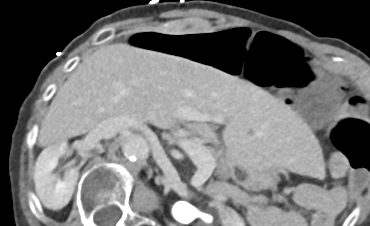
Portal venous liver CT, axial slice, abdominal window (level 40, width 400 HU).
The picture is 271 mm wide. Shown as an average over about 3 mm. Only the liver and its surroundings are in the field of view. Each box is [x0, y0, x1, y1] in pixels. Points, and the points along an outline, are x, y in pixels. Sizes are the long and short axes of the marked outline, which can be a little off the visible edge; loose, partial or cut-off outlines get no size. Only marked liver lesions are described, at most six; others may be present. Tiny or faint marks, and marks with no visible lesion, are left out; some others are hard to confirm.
This slice shows a hypoattenuating focal lesion in the left lobe, about 5 mm. It is too small to characterize. Position: [248, 129, 253, 134].